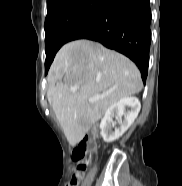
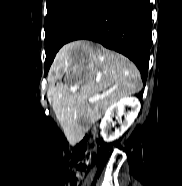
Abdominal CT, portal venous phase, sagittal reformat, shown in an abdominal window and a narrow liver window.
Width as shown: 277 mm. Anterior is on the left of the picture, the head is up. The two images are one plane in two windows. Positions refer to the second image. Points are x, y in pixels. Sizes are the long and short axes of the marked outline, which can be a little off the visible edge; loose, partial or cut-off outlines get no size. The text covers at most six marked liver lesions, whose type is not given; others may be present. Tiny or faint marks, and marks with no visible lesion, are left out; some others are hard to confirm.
Findings: This plane shows at least three marked liver lesions. (1) Lobulated hypoattenuating mass mainly in the right lobe, 64 x 57 mm overall, at (80, 71). (2) Hypoattenuating focal lesion, 21 x 17 mm, in the right liver lobe, at (83, 121). (3) Hypoattenuating lesion in the right liver lobe, subcapsular, at (95, 46). Lesion 1 is hypoattenuating to the liver parenchyma by about 25 HU (90 versus 115 HU). Its outline is notched, as when neighboring lesions touch.
Conclusion: Multiple liver lesions in the right lobe, up to 6.4 cm here. All are hypoattenuating to the liver.